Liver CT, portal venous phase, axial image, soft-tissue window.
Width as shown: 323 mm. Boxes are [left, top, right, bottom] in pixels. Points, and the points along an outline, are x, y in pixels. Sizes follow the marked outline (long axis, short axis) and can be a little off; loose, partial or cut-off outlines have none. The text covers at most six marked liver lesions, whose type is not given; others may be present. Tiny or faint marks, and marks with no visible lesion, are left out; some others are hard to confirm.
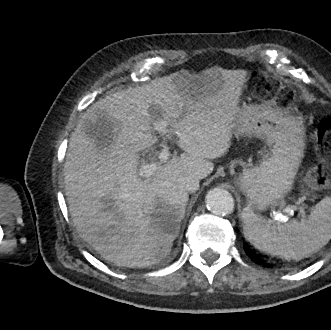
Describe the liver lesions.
There are five marked areas on this slice; they are parts of four liver lesions. (1) Hypoattenuating lesion in the left liver lobe, at (198, 84). (2) Rounded hypoattenuating lesion, 46 x 39 mm, in the right hepatic lobe, outline 95,108 99,108 107,111 113,117 120,121 121,123 121,132 119,138 108,153 100,154 95,152 92,148 90,141 85,136 84,132 82,130 83,120. (3a) Hypoattenuating, poorly enhancing part, 43 x 34 mm, mostly in the right hepatic lobe, outline 156,197 160,197 171,204 177,205 181,209 181,217 179,222 179,227 176,234 164,240 161,240 155,236 151,232 149,226 148,214 152,206 153,201. (3b) Hypoattenuating part, in the right liver lobe, posteriorly, at (108, 206). (4) 18 x 14 mm hypoattenuating, poorly enhancing lesion in the liver, outline 152,104 157,104 162,109 163,115 161,119 153,120 151,118 148,112 148,108.
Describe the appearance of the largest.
Lesion 1 is hypoattenuating to the liver parenchyma by about 40 HU (30 versus 70 HU). Its attenuation is heterogeneous, from about -60 to 50 HU.